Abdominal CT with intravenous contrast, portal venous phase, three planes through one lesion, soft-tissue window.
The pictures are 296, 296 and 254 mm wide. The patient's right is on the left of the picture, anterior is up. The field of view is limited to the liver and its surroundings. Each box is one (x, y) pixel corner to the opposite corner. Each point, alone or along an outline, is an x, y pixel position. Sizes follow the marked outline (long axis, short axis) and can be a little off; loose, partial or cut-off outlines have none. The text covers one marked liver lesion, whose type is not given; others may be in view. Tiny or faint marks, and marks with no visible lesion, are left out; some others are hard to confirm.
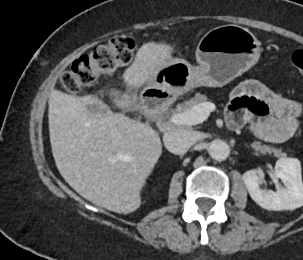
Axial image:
Oval hypoattenuating, poorly enhancing focal lesion in the right liver lobe, about 2.1 x 1.3 cm. It is hypoattenuating to the liver parenchyma by about 45 HU (50 versus 95 HU). It lies within (86, 102) to (107, 115).
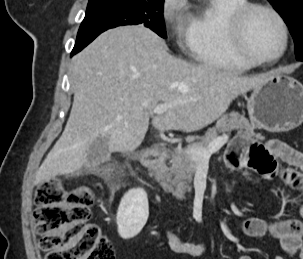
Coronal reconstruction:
2.9 x 2.0 cm. Position: (86, 137) to (108, 162).
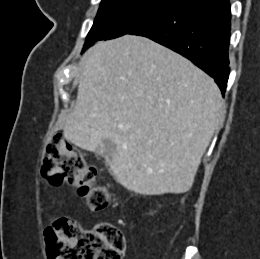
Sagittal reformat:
2.3 x 1.8 cm. Its bounding box is (97, 138) to (115, 161).
IMPRESSION: The lesion spans 22 mm transverse, 20 mm anteroposterior and 25 mm craniocaudal, volume about 3.9 mL.